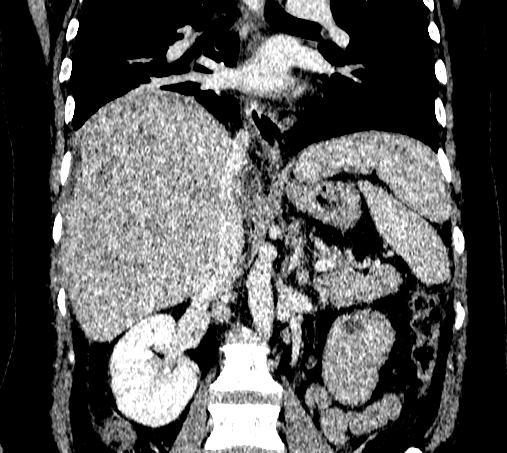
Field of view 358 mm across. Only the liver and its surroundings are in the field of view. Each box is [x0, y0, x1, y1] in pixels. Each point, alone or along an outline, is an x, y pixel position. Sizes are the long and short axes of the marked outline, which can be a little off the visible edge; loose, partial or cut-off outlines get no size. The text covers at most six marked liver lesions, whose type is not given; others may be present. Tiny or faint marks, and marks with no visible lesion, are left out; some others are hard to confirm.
CT of the upper abdomen, coronal reformatted image, narrow liver window (level 50, width 180 HU).
Findings: A hypoattenuating focal lesion is seen in the right hepatic lobe. It measures about 55 HU against about 75 HU in the liver around it. It lies at (102, 179).
IMPRESSION: Hypoattenuating focal lesion in the right hepatic lobe.